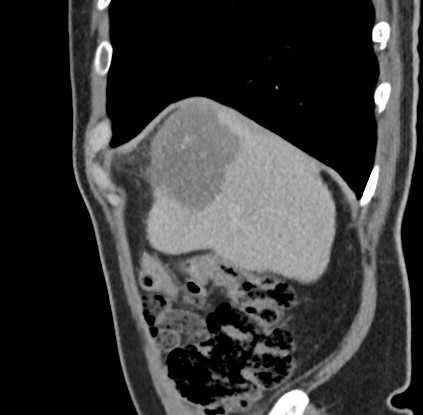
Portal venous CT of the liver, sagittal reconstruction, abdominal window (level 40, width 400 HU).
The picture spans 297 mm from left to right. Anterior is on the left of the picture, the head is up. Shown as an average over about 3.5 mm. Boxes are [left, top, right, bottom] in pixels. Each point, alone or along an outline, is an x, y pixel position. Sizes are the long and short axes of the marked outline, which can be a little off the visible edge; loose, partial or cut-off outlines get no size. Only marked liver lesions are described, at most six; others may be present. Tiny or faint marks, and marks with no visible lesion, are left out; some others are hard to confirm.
This plane shows a hypoattenuating, poorly enhancing mass in the right hepatic lobe, about 74 x 58 mm. Its attenuation is about 45 HU; the adjacent liver is about 95 HU. It lies within [150, 108, 241, 212].